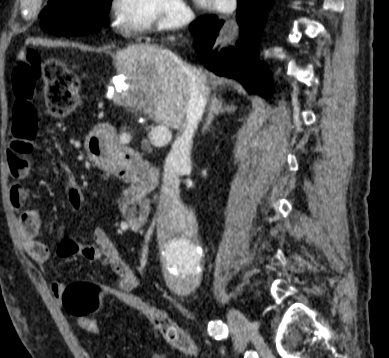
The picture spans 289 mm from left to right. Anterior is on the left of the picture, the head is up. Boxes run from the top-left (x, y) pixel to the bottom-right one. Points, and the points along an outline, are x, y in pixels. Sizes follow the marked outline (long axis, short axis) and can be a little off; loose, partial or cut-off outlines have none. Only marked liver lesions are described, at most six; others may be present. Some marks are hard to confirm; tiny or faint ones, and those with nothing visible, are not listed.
Abdominal CT with intravenous contrast, portal venous phase, sagittal reformat, abdominal window (level 50, width 400 HU).
- Findings: This plane shows a hypoattenuating mass lesion in the liver, about 37 by 25 mm.
- Appearance: It is hypoattenuating to the liver parenchyma by about 40 HU (65 versus 105 HU). It shows heterogeneous contrast enhancement, from about 40 to 100 HU.
- Position: It lies within (125, 59) to (157, 108).
- Impression: Hypoattenuating mass lesion, 3.7 cm, in the liver.